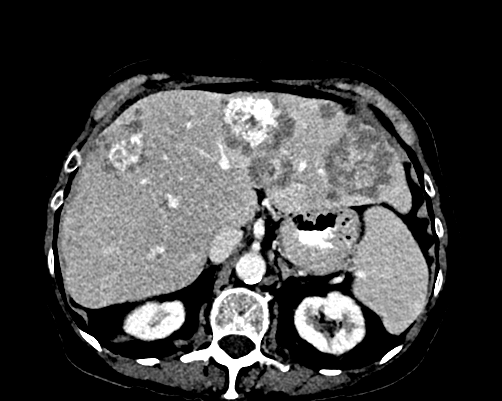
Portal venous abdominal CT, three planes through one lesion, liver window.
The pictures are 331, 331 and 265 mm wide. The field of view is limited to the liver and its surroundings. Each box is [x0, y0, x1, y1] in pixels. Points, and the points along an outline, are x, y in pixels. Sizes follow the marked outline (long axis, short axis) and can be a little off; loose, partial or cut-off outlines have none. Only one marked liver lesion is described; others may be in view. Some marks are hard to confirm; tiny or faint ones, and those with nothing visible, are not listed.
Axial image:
There is a heterogeneously enhancing mass in the left lobe, measuring about 6.9 x 4.6 cm. Location on the image: [224, 93, 294, 187].
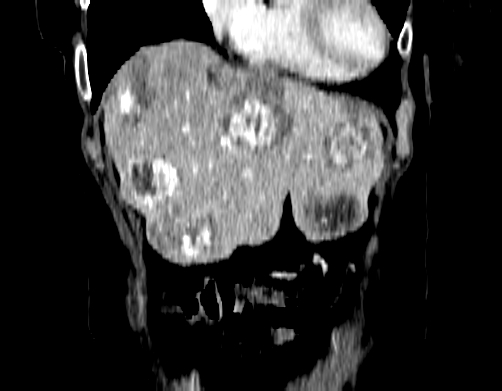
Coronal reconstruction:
Position: (258, 117).
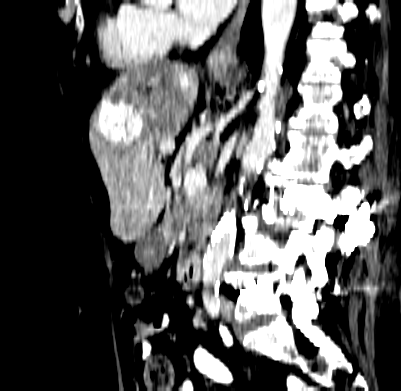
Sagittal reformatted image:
It lies at (147, 102).
Impression: Heterogeneously enhancing mass in the left lobe.